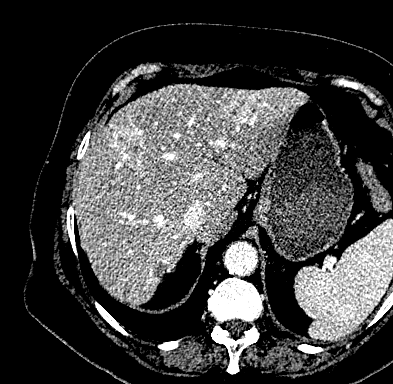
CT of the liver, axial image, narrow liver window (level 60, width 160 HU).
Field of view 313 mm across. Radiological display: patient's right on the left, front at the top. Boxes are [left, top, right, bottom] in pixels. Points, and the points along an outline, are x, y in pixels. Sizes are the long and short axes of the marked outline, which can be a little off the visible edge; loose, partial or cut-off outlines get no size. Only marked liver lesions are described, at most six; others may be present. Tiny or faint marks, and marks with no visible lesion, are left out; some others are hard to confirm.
This slice shows three marked areas, which belong to two liver lesions. (1) Round hypoattenuating focal lesion, 11 by 10 mm, in the right hepatic lobe, toward the back, abutting the liver capsule, within [155, 263, 167, 275]. (2a) Part, in the liver, at (122, 141). (2b) 7 mm hypoattenuating part in the liver, within [130, 145, 137, 152]. Lesion 1 measures about 50 HU against about 85 HU in the liver around it.